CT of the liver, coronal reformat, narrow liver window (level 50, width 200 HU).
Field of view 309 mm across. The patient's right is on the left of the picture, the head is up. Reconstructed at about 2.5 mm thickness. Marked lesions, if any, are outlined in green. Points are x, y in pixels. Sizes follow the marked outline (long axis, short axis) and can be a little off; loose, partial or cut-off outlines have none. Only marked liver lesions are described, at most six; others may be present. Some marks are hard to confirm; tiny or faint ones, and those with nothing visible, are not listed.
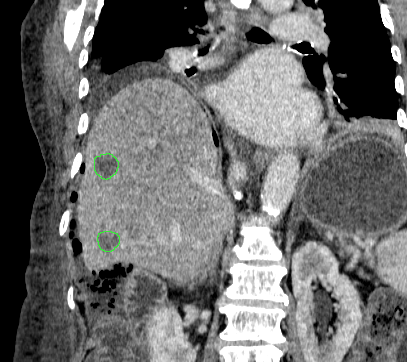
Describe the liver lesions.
This plane shows two marked liver lesions. (1) Round hypoattenuating lesion, 19 by 18 mm, in the right liver lobe, at (106, 165). (2) Round hypoattenuating lesion, 16 by 15 mm, in the right liver lobe, at (107, 240).
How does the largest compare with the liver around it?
Lesion 1 measures about 30 HU against about 65 HU in the liver around it.